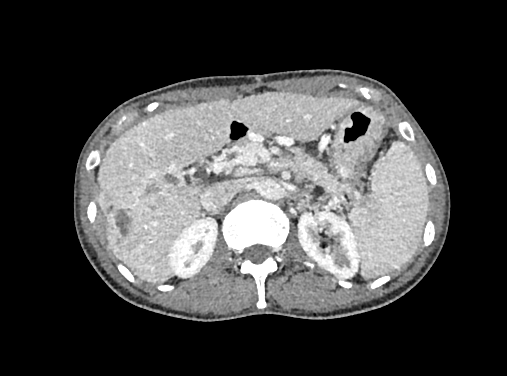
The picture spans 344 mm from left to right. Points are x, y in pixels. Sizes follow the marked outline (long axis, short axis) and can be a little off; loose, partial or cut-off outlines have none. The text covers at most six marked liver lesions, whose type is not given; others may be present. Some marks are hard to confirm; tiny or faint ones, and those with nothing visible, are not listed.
Liver CT, axial slice, abdominal window (level 50, width 400 HU).
On this image: At least two marked liver lesions are seen on this slice. (1) Hypoattenuating lesion in the right lobe, at (123, 221). (2) Hypoattenuating lesion, in the right lobe, at (151, 188). This slice passes near its upper end. Lesion 1 measures about 80 HU against about 155 HU in the liver around it. It is well circumscribed.
Conclusion: Multiple liver lesions in the right lobe.